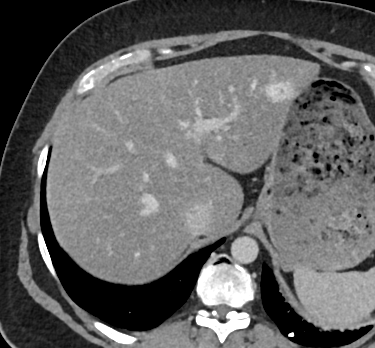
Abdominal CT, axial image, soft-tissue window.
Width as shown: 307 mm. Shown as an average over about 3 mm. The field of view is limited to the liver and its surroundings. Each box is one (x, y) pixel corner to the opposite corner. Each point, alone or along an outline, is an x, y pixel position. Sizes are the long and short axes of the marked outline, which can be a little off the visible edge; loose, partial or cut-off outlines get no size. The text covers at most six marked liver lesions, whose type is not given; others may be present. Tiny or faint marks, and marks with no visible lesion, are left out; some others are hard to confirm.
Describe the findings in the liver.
Hyperattenuating lesion in the left liver lobe, about 2.4 x 1.9 cm.
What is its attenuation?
It is hyperattenuating to the liver parenchyma by about 75 HU (130 versus 55 HU). Its attenuation is heterogeneous, from about 95 to 160 HU.
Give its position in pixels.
Location on the image: (267, 82) to (294, 103).